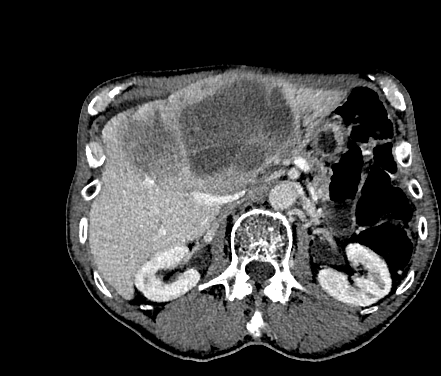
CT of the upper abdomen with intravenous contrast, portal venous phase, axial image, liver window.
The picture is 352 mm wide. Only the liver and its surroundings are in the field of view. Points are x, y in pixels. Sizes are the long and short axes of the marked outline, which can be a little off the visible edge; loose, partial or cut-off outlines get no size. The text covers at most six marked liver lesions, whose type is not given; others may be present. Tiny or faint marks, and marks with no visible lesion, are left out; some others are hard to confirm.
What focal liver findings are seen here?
This slice shows a large lobulated poorly enhancing, hypoattenuating mass lesion in the liver.
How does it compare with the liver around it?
Its attenuation is about 50 HU; the adjacent liver is about 90 HU. Its outline is notched, as when neighboring lesions touch.
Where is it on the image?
Position: (234, 131).